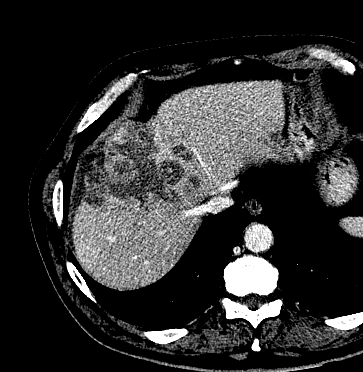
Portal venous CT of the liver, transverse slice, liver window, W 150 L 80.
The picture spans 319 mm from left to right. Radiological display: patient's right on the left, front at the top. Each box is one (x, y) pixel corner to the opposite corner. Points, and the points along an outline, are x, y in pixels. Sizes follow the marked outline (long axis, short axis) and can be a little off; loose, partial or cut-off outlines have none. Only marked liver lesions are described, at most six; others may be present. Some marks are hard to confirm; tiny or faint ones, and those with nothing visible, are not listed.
- Findings: One marked liver lesion appears as two separate parts on this slice. (1a) Large lobulated poorly enhancing, hypoattenuating part, mainly in the right lobe, at (130, 173). (1b) 20 x 11 mm ovoid hypoattenuating, poorly enhancing part in the liver, within (173, 145) to (193, 161).
- Appearance: Part 1a measures about 50 HU against about 85 HU in the liver around it. It could be a cluster of lesions or two adjacent lesions that have merged.